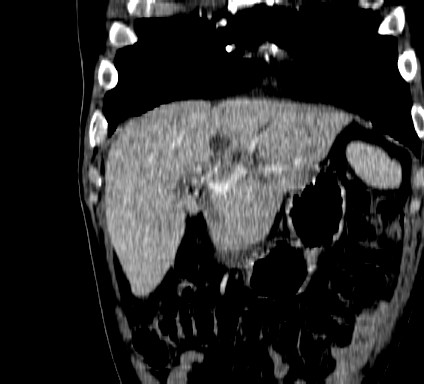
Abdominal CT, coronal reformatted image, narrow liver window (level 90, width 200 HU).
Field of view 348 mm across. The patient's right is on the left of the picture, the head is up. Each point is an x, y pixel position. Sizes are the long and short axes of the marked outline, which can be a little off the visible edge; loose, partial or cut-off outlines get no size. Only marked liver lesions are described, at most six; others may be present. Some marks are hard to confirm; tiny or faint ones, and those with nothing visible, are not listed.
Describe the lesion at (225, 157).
Large hypoattenuating mass in the left hepatic lobe. Only its margin lies in this plane. It is hypoattenuating to the liver parenchyma by about 35 HU (70 versus 105 HU). Its attenuation is heterogeneous, from about 35 to 105 HU. It may consist of adjoining lesions.
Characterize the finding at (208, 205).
Hypoattenuating lesion mainly in the left lobe. It measures about 70 HU against about 105 HU in the liver around it.
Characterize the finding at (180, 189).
Hypoattenuating lesion in the liver, about 11 x 10 mm. It measures about 55 HU against about 100 HU in the liver around it.